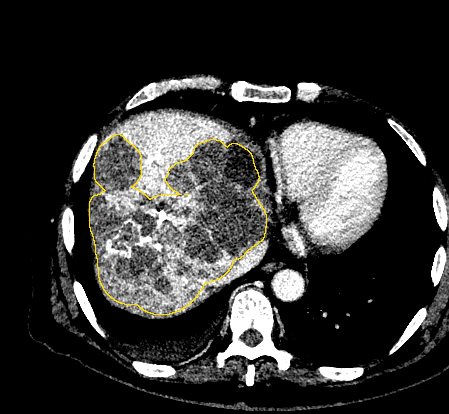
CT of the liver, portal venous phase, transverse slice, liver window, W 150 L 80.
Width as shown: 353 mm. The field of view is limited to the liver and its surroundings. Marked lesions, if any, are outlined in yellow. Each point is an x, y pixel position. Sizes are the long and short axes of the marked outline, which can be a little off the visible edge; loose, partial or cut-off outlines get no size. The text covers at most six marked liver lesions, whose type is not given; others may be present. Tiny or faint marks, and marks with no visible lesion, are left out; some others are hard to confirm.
FINDINGS: There is a lobulated hypoattenuating mass in the liver, measuring about 15.7 x 13.7 cm overall. It is hypoattenuating to the liver parenchyma by about 45 HU (70 versus 115 HU). It is heterogeneous, ranging from about 30 to 130 HU. It may consist of adjoining lesions. A markedly hyperattenuating focus of over 1000 HU lies within it.
IMPRESSION: Lobulated hypoattenuating mass in the liver, 15.7 cm on this slice.